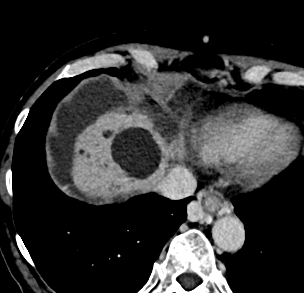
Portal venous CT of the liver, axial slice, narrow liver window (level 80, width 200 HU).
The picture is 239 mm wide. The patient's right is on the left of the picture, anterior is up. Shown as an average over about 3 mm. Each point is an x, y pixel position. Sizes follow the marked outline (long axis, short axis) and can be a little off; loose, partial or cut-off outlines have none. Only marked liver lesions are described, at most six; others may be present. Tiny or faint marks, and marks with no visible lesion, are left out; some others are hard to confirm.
- Findings: This slice shows three marked liver lesions. (1) Hypoattenuating lesion, 41 x 35 mm, in the liver, at (135, 150). (2) Hypoattenuating lesion, 7 mm, in the liver, at (106, 134). (3) 4 mm hypoattenuating lesion in the right lobe, at (81, 151). At this size, lesions 2 and 3 are too small to characterize.
- Appearance: Lesion 1's attenuation is about 10 HU; the adjacent liver is about 95 HU. It is well circumscribed.
- Impression: Multiple liver lesions, up to 4.1 cm here. All are hypoattenuating to the liver.